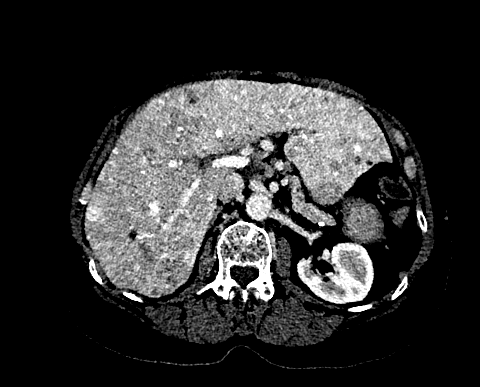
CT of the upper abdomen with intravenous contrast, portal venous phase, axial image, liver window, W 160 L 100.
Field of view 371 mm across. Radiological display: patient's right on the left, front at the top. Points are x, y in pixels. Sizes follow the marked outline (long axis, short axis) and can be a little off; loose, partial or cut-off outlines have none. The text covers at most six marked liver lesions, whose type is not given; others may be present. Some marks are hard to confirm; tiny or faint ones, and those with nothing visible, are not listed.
Description: This slice shows at least four marked areas, which belong to at least three liver lesions. (1) Mildly hypoattenuating lesion in the right liver lobe, toward the back, at (173, 268). (2a) Hypoattenuating part, in the left lobe, at (335, 166). It is larger on the slices above. (3) 6 mm hypoattenuating lesion in the right liver lobe, at (132, 234). (2b) Hypoattenuating part in the left liver lobe, at (357, 159). This slice passes near its lower end. At this size, lesion 3 is too small to characterize. Lesion 1 measures about 105 HU against about 120 HU in the liver around it. It may consist of adjoining lesions.
Conclusion: Multiple liver lesions in both lobes. All are hypoattenuating to the liver.